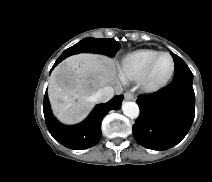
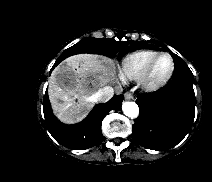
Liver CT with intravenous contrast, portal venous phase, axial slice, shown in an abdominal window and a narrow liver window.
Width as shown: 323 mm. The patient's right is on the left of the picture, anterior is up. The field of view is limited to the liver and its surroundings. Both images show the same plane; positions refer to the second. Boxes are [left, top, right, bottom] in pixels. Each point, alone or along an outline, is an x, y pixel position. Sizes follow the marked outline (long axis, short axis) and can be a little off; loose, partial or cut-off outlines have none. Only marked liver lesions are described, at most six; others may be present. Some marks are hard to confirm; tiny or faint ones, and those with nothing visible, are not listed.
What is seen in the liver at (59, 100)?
Hypoattenuating lesion in the right liver lobe.
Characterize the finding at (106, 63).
Faintly hypoattenuating lesion in the left lobe. Its attenuation is about 90 HU; the adjacent liver is about 100 HU.
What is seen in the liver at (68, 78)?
Large lobulated hypoattenuating lesion in the liver. It measures about 90 HU against about 115 HU in the liver around it. It may consist of adjoining lesions.